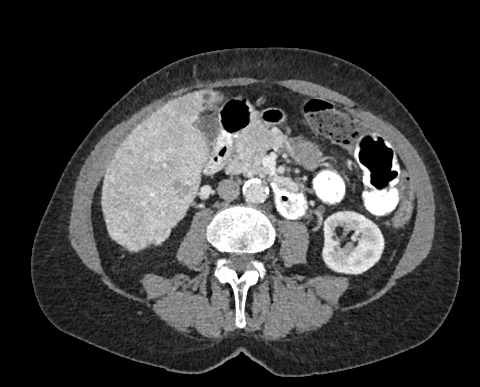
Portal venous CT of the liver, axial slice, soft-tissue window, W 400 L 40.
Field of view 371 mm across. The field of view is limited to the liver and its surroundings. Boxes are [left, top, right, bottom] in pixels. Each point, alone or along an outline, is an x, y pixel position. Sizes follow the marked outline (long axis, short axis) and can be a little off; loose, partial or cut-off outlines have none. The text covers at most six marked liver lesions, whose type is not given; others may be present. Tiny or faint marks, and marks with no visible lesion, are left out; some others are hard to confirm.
At least two marked liver lesions are seen on this slice. (1) Oval hypoattenuating lesion, 14 by 9 mm, in the right hepatic lobe, within [171, 180, 188, 194]. (2) Hypoattenuating focal lesion, 5 mm, in the left liver lobe, within [204, 94, 209, 98]. Lesion 2 is too small to characterize. Lesion 1 measures about 90 HU against about 130 HU in the liver around it.